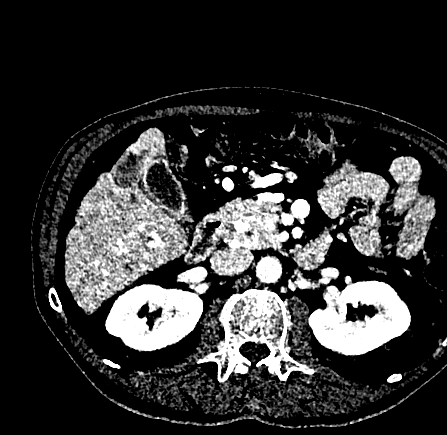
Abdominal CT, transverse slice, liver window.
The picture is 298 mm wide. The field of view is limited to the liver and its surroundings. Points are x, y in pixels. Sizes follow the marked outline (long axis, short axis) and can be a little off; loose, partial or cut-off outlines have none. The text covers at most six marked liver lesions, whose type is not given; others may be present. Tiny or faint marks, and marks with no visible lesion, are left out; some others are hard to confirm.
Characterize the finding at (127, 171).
Oval hypoattenuating lesion mainly in the right lobe, subcapsular, about 2.7 x 1.8 cm. Its attenuation is about 70 HU; the adjacent liver is about 140 HU. Its attenuation is heterogeneous, from about 30 to 105 HU.
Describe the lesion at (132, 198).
Hypoattenuating lesion in the right liver lobe. This slice passes near its upper end.